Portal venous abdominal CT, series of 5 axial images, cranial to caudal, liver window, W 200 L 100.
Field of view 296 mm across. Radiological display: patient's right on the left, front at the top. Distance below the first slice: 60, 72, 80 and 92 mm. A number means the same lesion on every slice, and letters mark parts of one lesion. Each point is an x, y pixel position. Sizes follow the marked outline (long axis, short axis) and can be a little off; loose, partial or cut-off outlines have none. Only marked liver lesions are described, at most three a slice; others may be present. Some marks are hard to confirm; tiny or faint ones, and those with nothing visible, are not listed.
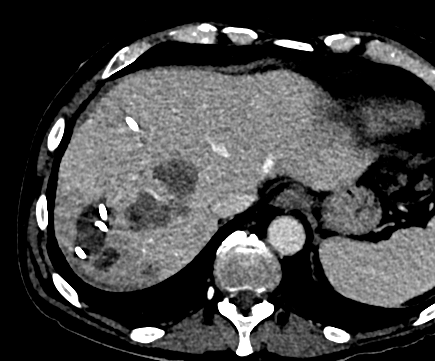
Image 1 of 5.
This slice shows three marked areas that join into one lesion outside it. (1a) Lobulated hypoattenuating part, 61 by 37 mm overall, mostly in the right hepatic lobe, at (177, 178). (1b) Hypoattenuating part, in the right liver lobe, toward the back, at (103, 253). (1c) Hypoattenuating part in the right lobe, posteriorly, at (149, 274). Part 1a is hypoattenuating to the liver parenchyma by about 45 HU (65 versus 110 HU). Its outline is notched, as when neighboring lesions touch.
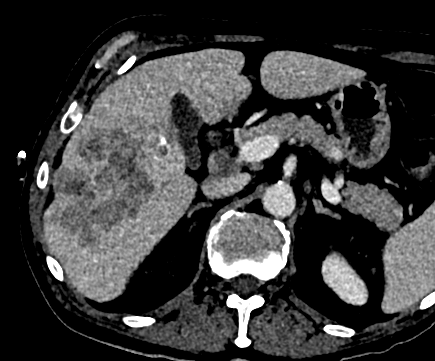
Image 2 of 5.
(2) There is a hypoattenuating lesion mainly in the right lobe, measuring about 102 by 64 mm. Its attenuation is about 85 HU; the adjacent liver is about 110 HU. It enhances unevenly, from about 55 to 115 HU.
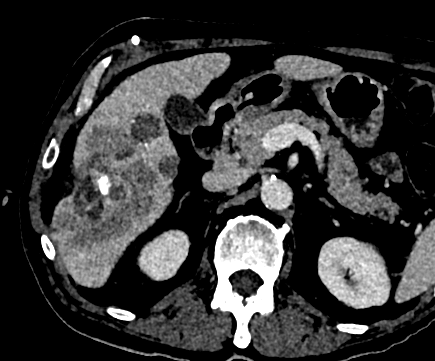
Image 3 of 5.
(2) There is a large lobulated hypoattenuating lesion mainly in the right lobe. It is hypoattenuating to the liver parenchyma by about 35 HU (75 versus 110 HU). Its attenuation is heterogeneous, from about 40 to 115 HU. Position: (113, 187).
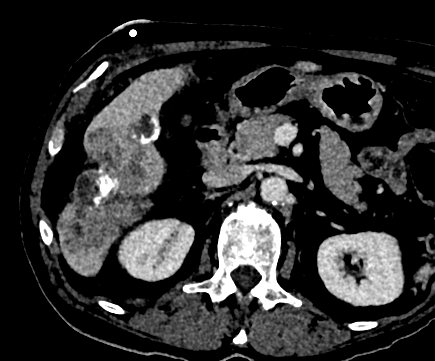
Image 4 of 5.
(2) This slice shows a large lobulated mass in the right liver lobe, subcapsular. It is heterogeneous, ranging from about 40 to 130 HU. It could be a cluster of lesions or two adjacent lesions that have merged. It lies at (94, 214).
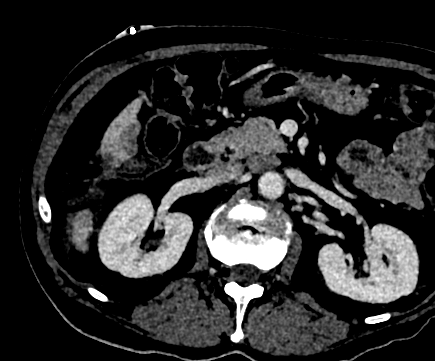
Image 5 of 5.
This slice shows two marked areas that join into one lesion outside it. (2a) Part in the right lobe, at (127, 147). It is larger on the slices above. (2b) Part in the right lobe, at (83, 220). It is larger on the slices above. Part 2a may consist of adjoining lesions.
Conclusion: Marked liver lesions in the right lobe, with areas that join one another between slices.